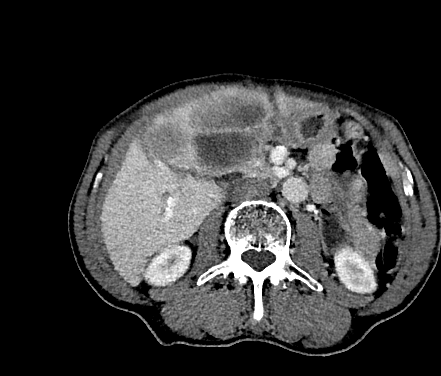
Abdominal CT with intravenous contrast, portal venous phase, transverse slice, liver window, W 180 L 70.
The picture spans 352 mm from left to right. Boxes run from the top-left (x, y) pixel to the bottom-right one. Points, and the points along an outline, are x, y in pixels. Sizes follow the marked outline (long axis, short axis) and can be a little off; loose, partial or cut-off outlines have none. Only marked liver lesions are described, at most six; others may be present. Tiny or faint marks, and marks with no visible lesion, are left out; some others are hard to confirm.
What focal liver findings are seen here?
One marked liver lesion appears as at least two separate parts on this slice. (1a) Poorly enhancing, hypoattenuating part, 7.0 x 5.4 cm, mainly in the left lobe, within (193, 97) to (269, 168). (1b) 3.8 x 3.1 cm hypoattenuating part mostly in the right hepatic lobe, within (140, 123) to (186, 160).
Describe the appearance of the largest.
Part 1a is hypoattenuating to the liver parenchyma by about 30 HU (50 versus 80 HU).